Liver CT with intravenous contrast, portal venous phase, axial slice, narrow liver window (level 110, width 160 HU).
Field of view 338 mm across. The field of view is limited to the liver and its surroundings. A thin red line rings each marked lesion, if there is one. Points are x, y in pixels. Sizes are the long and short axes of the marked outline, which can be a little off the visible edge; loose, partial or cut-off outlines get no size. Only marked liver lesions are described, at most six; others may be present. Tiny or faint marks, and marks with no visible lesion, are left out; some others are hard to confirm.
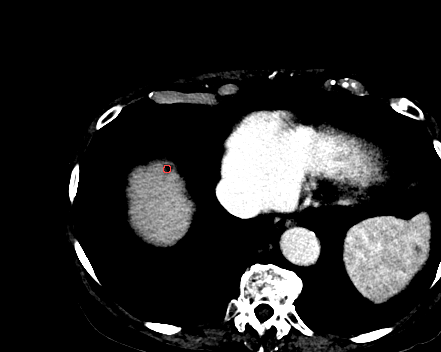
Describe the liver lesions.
There is a hypoattenuating lesion in the right lobe, measuring about 5 mm. It is too small to characterize.